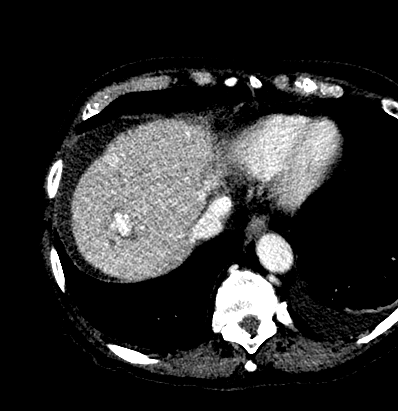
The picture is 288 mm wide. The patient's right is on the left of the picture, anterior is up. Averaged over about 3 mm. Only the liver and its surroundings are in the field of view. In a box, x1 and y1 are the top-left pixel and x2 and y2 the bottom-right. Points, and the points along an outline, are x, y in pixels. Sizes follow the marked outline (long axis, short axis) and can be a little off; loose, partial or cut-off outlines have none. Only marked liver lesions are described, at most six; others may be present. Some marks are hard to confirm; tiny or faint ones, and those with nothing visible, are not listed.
Portal venous liver CT, axial slice, liver window.
{"findings": "There is a lesion with heterogeneous enhancement in the right lobe.", "position": "It lies at (119, 227).", "impression": "Lesion with heterogeneous enhancement in the right lobe."}